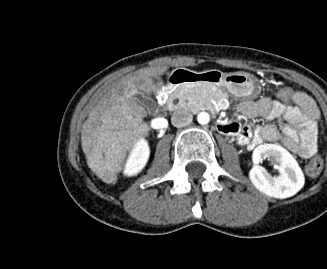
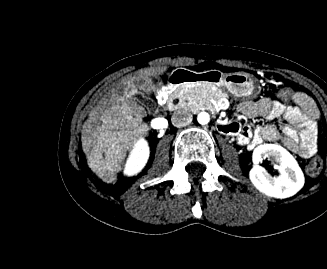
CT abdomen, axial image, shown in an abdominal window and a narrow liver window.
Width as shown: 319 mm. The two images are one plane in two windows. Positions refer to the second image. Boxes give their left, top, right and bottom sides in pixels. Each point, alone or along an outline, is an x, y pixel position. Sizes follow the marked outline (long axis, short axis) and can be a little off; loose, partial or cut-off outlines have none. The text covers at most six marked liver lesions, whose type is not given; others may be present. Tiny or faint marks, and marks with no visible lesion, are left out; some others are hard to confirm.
Findings: This slice shows a slightly hypoattenuating lesion in the right hepatic lobe, anteriorly. It is larger on the slices above. It measures about 80 HU against about 95 HU in the liver around it. It lies at (113, 98).
Conclusion: Slightly hypoattenuating lesion in the right hepatic lobe.